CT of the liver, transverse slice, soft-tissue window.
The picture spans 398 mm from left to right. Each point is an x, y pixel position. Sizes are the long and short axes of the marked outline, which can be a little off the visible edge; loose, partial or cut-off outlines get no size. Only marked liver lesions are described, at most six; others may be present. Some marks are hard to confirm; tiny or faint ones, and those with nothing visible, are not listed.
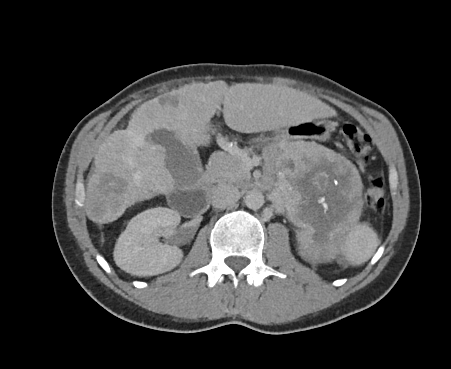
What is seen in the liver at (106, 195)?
Ovoid hypoattenuating mass lesion in the right liver lobe, about 46 x 33 mm. It measures about 55 HU against about 80 HU in the liver around it.
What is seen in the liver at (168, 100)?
Ovoid hypoattenuating focal lesion in the liver, about 18 x 10 mm. Its attenuation is about 45 HU; the adjacent liver is about 85 HU.